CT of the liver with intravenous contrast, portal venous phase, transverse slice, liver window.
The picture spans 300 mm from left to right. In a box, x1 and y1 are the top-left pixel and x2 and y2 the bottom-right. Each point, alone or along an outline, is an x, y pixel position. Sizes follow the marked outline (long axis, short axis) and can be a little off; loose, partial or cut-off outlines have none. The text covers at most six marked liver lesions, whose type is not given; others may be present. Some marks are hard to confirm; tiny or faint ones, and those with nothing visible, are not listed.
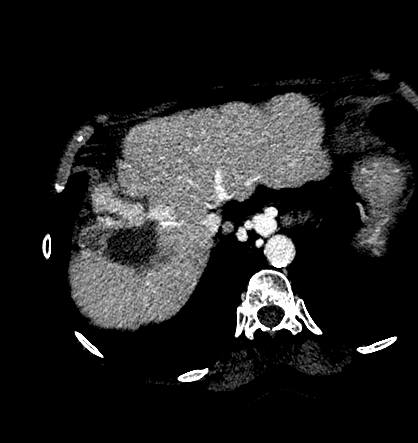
{"findings": "There is a poorly enhancing, hypoattenuating lesion in the right lobe.", "appearance": "Its attenuation is about 45 HU; the adjacent liver is about 115 HU.", "position": "(137, 247).", "impression": "Poorly enhancing, hypoattenuating lesion in the right lobe."}